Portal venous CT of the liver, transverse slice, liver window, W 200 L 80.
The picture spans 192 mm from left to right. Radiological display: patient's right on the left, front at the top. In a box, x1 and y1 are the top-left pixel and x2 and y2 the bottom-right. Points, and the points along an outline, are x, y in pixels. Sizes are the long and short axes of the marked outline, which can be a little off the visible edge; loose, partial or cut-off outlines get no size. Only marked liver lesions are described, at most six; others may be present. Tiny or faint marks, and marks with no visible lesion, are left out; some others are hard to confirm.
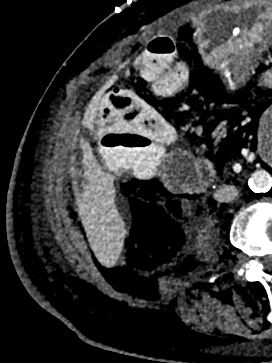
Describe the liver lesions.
A poorly enhancing, hypoattenuating lesion is seen in the right hepatic lobe.
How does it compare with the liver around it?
Its attenuation is about 55 HU; the adjacent liver is about 95 HU.
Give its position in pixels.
Location on the image: (81, 157).